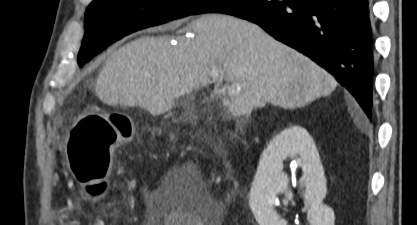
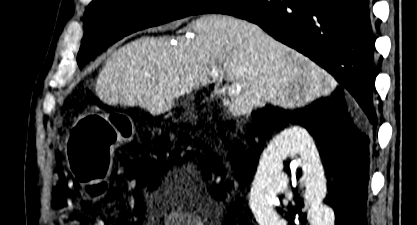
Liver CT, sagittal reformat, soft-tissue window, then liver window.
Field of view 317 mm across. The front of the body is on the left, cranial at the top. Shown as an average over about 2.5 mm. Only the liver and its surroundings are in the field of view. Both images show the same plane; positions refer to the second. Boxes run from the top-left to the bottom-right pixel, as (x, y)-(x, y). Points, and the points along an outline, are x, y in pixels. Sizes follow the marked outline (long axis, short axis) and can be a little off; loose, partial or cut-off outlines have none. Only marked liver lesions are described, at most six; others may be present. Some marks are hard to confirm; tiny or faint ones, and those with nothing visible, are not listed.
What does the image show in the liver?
A slightly hypoattenuating mass is seen in the right lobe, posteriorly.
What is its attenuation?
It measures about 75 HU against about 90 HU in the liver around it.
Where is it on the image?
Location on the image: (293, 91).